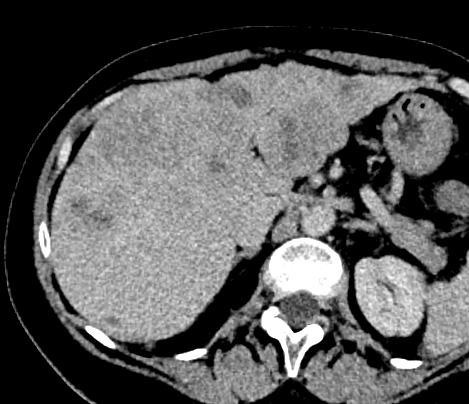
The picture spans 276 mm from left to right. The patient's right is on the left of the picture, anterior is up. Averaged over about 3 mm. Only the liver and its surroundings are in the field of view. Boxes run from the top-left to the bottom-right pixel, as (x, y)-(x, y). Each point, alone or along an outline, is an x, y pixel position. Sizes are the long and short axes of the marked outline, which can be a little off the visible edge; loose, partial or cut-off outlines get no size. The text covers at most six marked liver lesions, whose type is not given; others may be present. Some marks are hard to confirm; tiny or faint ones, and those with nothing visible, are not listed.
CT abdomen, transverse slice, liver window, W 200 L 50.
Findings: There are at least seven marked areas on this slice; they are parts of at least six liver lesions. (1) Faintly hypoattenuating mass lesion mainly in the left lobe, at (303, 135). (2a) Faintly hypoattenuating part, in the right lobe, anteriorly, at (130, 139). (2b) Hypoattenuating part, in the liver, at (222, 99). (3) Hypoattenuating lesion, 29 x 21 mm, in the right hepatic lobe, outline (75, 197) (85, 197) (97, 203) (103, 203) (112, 214) (112, 223) (110, 227) (93, 235) (88, 235) (79, 230) (67, 212) (68, 202). (4) Faintly hypoattenuating lesion, in the liver, at (219, 168). (5) Hypoattenuating lesion, in the left hepatic lobe, at (349, 88). Lesion 1 is hypoattenuating to the liver parenchyma by about 15 HU (60 versus 75 HU).
Impression: Multiple liver lesions in both lobes. All are hypoattenuating to the liver.